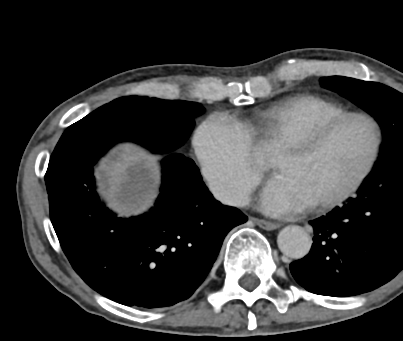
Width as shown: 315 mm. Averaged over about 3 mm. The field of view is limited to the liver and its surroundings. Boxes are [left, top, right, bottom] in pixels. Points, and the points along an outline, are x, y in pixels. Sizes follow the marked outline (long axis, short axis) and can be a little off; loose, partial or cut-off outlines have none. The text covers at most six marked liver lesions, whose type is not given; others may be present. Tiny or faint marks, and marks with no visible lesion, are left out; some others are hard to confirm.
Portal venous abdominal CT, axial slice, soft-tissue window, W 360 L 60.
One marked liver lesion appears as two separate parts on this slice. (1a) Oval hypoattenuating part, in the right hepatic lobe, at (139, 183). This slice passes near its upper end. (1b) Poorly enhancing, hypoattenuating part, in the right lobe, subcapsular, at (117, 154). It is larger on the slices below. Part 1a is hypoattenuating to the liver parenchyma by about 25 HU (40 versus 65 HU).